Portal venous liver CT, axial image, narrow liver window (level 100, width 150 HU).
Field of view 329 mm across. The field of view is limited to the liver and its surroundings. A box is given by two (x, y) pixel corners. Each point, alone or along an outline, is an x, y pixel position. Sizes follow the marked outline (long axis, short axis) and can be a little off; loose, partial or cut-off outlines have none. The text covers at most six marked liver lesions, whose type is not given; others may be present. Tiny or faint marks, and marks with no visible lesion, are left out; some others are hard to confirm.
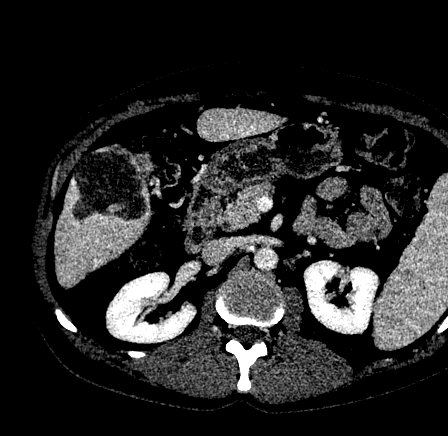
This slice shows a large hypoattenuating lesion in the right liver lobe. It is larger on the slices above. It measures about 35 HU against about 115 HU in the liver around it. It enhances only in part. Position: (109, 181).